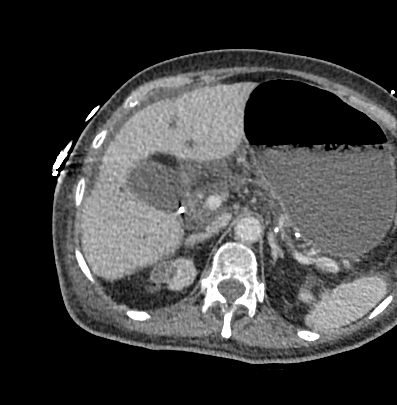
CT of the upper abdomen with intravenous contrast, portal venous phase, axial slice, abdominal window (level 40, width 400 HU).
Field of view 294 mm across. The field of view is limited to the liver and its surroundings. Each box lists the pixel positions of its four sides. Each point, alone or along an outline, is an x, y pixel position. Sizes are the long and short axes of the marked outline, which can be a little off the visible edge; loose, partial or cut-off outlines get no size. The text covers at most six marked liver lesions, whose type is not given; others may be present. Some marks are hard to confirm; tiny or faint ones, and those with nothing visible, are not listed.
FINDINGS: There is a hypoattenuating focal lesion in the liver. This slice passes near its upper end. It lies at (189, 143).
Impression: Hypoattenuating focal lesion in the liver.